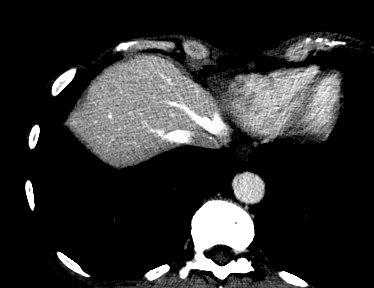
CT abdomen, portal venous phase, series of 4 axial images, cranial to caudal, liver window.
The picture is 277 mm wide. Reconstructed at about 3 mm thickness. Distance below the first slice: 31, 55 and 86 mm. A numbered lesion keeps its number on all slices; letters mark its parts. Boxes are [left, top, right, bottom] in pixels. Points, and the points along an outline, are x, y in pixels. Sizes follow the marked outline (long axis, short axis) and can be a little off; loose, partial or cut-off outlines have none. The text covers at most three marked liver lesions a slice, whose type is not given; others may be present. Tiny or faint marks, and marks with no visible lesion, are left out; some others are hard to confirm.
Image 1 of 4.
No marked lesion here.
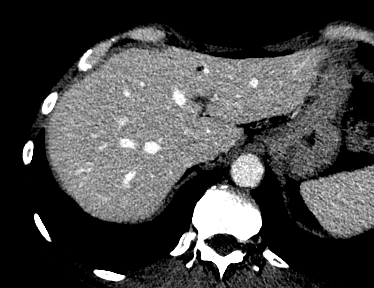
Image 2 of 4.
(1) Hypoattenuating lesion in the left lobe, about 5 mm. It is too small to characterize. It lies within [197, 66, 202, 71].
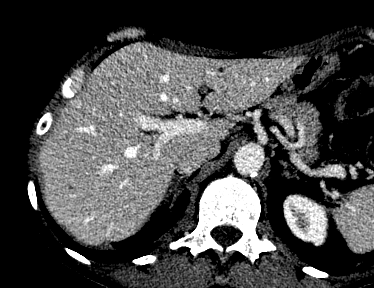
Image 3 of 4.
(2) Hypoattenuating lesion in the left lobe, about 5 mm. It is too small to characterize. Position: [218, 67, 223, 72].
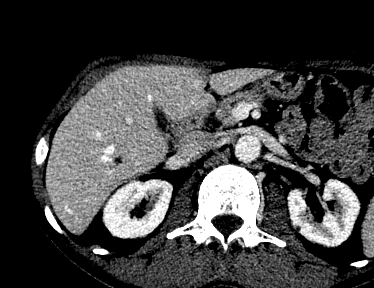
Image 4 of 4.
Two focal liver lesions are marked on this slice. (3) Hypoattenuating lesion, in the left liver lobe, at (205, 73). (4) Hypoattenuating focal lesion, 6 mm, in the right lobe, within [114, 157, 121, 163]. Lesion 4 is too small to characterize.
Impression: These slices show four marked liver lesions in both lobes.